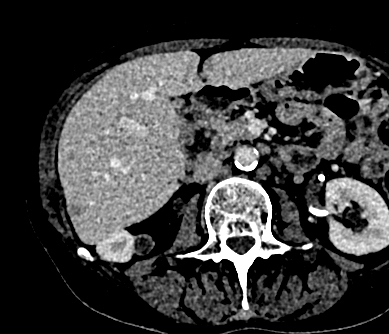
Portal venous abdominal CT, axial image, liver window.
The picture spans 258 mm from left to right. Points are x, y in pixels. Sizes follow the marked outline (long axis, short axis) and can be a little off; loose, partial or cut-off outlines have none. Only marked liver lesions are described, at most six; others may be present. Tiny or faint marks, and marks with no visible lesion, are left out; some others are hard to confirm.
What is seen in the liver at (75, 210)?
Hypoattenuating lesion in the right liver lobe, about 0.9 cm. It is too small to characterize.
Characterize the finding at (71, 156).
Hypoattenuating focal lesion in the right lobe.